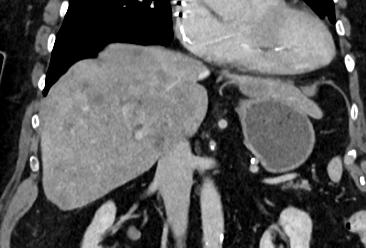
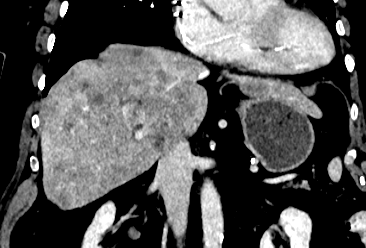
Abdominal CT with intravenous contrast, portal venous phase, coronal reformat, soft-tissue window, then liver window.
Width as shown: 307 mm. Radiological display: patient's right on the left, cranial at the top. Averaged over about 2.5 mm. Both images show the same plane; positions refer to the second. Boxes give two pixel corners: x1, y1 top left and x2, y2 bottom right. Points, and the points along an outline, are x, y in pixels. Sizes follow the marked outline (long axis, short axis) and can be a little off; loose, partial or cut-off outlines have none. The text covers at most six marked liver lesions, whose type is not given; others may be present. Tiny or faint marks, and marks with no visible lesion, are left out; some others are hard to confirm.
At least four marked liver lesions are seen on this plane. (1) Large slightly hypoattenuating lesion, in the liver, at (165, 110). (2) Lobulated hypoattenuating focal lesion, in the right liver lobe, at (95, 99). (3) Faintly hypoattenuating lesion in the right liver lobe, abutting the liver capsule, at (119, 174). (4) Rounded hypoattenuating lesion, 13 x 11 mm, in the right liver lobe, abutting the liver capsule, outline 61,193 68,196 68,204 65,207 59,205 55,200 56,196. Lesion 1 measures about 75 HU against about 90 HU in the liver around it. It may consist of adjoining lesions.